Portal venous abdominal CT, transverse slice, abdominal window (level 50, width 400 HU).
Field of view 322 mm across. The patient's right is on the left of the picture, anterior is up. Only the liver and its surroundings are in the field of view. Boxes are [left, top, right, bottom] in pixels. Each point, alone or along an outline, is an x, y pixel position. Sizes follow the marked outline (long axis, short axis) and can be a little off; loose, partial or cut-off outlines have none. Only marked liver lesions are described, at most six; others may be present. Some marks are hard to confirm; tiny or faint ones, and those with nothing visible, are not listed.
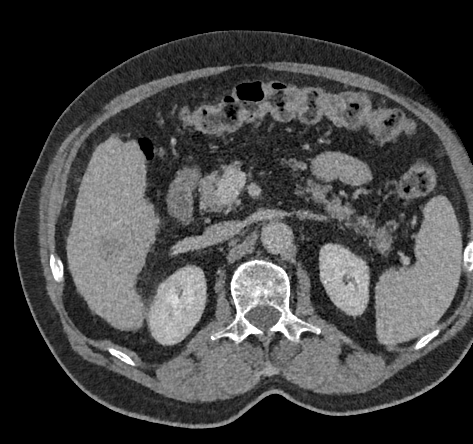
FINDINGS: This slice shows a hypoattenuating focal lesion in the right liver lobe, about 20 by 16 mm. Its attenuation is about 60 HU; the adjacent liver is about 85 HU. Location on the image: [98, 237, 125, 260].
Impression: Hypoattenuating focal lesion, 2.0 cm, in the right liver lobe.